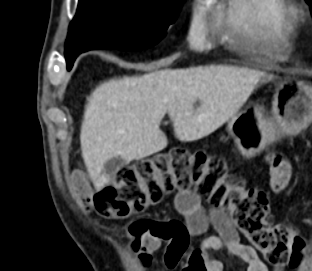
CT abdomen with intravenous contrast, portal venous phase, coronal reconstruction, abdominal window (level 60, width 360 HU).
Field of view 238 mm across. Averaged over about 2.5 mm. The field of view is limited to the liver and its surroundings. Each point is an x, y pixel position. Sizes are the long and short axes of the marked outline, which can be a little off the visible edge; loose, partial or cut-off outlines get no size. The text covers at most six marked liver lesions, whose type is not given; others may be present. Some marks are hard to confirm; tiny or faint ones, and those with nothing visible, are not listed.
There is a hypoattenuating focal lesion in the left liver lobe, measuring about 9 by 7 mm. It is too small to characterize. Location on the image: (197, 103).